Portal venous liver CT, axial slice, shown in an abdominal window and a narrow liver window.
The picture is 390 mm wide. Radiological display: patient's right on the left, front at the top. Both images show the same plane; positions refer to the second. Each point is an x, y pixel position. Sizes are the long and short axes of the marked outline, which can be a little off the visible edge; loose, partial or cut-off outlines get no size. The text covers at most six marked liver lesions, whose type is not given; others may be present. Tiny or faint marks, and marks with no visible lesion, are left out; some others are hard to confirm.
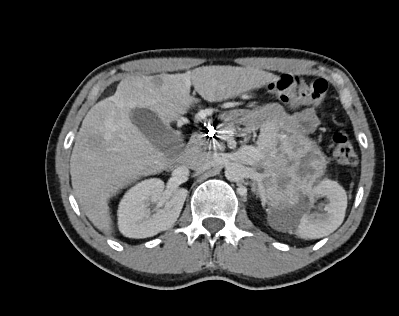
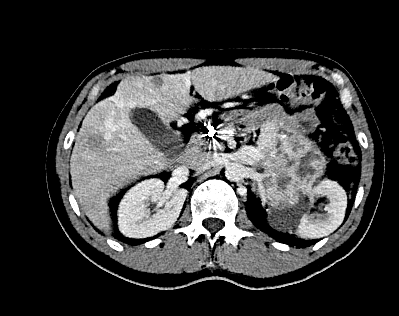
Description: This slice shows two marked liver lesions. (1) Hypoattenuating lesion, in the right lobe, at (93, 140). (2) Poorly enhancing, hypoattenuating lesion, 1.1 x 1.0 cm, in the liver, at (156, 81). Lesion 1 is hypoattenuating to the liver parenchyma by about 20 HU (65 versus 85 HU).
Conclusion: Two liver lesions on this slice.